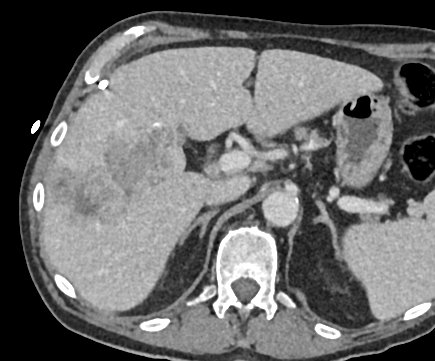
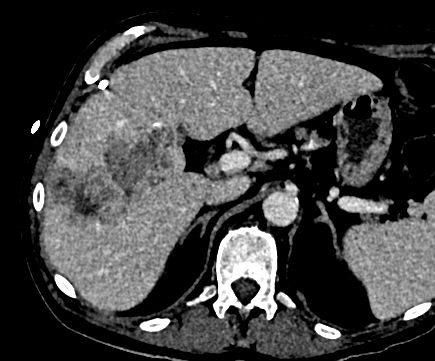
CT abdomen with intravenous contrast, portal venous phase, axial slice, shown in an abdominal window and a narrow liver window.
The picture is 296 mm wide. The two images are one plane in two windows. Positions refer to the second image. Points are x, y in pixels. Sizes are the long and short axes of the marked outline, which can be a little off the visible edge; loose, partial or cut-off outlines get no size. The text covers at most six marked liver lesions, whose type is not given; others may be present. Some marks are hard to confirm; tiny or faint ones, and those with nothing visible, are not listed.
There is a hypoattenuating mass lesion mainly in the right lobe, measuring about 9.6 x 4.7 cm overall. Its attenuation is about 80 HU; the adjacent liver is about 115 HU. It shows heterogeneous contrast enhancement, from about 40 to 110 HU. Its outline is notched, as when neighboring lesions touch.